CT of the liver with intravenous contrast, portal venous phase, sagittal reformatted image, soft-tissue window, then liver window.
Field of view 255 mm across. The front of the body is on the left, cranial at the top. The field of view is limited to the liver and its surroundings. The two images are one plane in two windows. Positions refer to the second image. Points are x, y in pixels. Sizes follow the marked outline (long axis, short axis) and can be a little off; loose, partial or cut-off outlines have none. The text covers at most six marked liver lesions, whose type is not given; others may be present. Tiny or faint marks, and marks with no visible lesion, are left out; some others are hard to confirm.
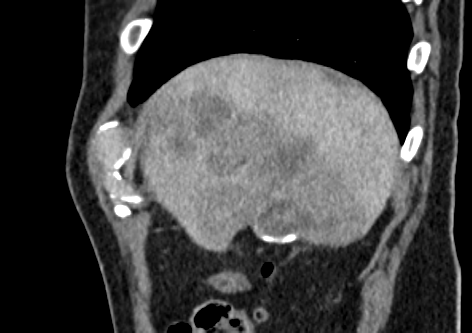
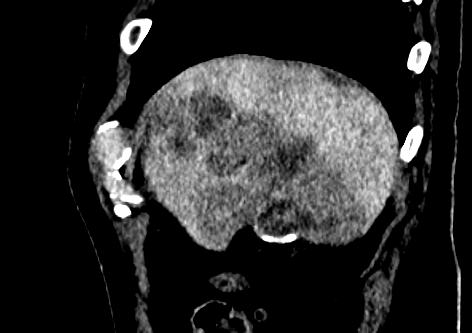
{"findings": "A large lobulated hypoattenuating mass is seen in the right hepatic lobe, subcapsular.", "appearance": "It measures about 60 HU against about 100 HU in the liver around it. It is partially enhancing, ranging from about 30 to 85 HU. Its outline is notched, as when neighboring lesions touch.", "position": "(261, 175).", "impression": "Large lobulated hypoattenuating mass in the right hepatic lobe on this plane."}